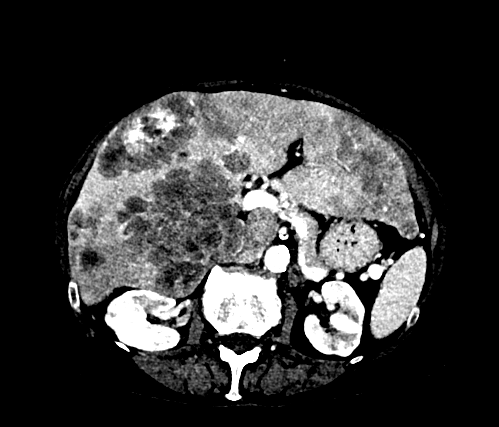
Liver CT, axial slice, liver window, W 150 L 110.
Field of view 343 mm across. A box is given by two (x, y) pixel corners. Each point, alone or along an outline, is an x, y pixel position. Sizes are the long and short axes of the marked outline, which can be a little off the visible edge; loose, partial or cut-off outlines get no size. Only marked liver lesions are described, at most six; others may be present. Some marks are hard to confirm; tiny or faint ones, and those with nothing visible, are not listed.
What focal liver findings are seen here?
This slice shows at least eight marked areas, which belong to at least four liver lesions. (1a) Hypoattenuating part, 98 x 88 mm, in the liver, within (117, 160)-(245, 295). (1b) Oval heterogeneous part, 79 x 43 mm, in the liver, within (98, 94)-(195, 177). (1c) Large lobulated mildly hypoattenuating part, in the left lobe, at (371, 166). (2) Lobulated hypoattenuating lesion, in the right lobe, at (90, 260). This slice passes near its lower end. (3) Hypoattenuating lesion in the right liver lobe, at (90, 221). (1d) Ovoid hypoattenuating part, 19 x 14 mm, in the left liver lobe, within (223, 152)-(249, 172).
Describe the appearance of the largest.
Part 1a is hypoattenuating to the liver parenchyma by about 50 HU (85 versus 135 HU). It is heterogeneous, ranging from about 55 to 115 HU.